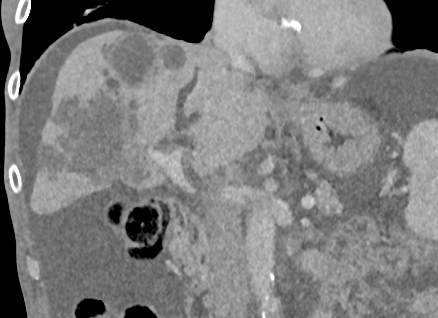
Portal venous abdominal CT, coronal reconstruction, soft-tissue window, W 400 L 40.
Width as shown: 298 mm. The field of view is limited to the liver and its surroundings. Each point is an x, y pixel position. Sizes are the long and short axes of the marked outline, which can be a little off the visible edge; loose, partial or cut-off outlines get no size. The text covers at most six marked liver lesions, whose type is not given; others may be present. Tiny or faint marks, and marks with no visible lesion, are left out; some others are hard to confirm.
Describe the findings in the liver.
Two focal liver lesions are marked on this plane. (1) 8.1 x 7.4 cm poorly enhancing, hypoattenuating lesion in the right liver lobe, at (99, 138). (2) Hypoattenuating mass lesion mainly in the right lobe, 5.3 x 3.8 cm overall, at (133, 57).
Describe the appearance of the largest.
Lesion 1 measures about 45 HU against about 95 HU in the liver around it.